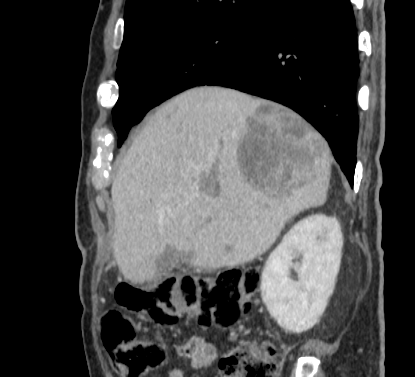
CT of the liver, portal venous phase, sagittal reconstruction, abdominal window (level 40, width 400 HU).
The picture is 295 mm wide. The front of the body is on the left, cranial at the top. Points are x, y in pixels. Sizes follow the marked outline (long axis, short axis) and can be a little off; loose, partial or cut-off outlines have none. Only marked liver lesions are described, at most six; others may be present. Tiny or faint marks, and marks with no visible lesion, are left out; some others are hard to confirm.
{"findings": "There is a round hypoattenuating mass lesion in the right lobe, abutting the liver capsule, measuring about 69 by 64 mm.", "appearance": "It measures about 55 HU against about 105 HU in the liver around it. It is partially enhancing, ranging from about 25 to 90 HU.", "impression": "Round hypoattenuating mass lesion in the right lobe, up to 6.9 cm here."}